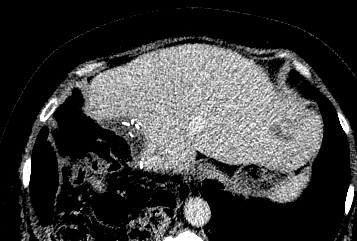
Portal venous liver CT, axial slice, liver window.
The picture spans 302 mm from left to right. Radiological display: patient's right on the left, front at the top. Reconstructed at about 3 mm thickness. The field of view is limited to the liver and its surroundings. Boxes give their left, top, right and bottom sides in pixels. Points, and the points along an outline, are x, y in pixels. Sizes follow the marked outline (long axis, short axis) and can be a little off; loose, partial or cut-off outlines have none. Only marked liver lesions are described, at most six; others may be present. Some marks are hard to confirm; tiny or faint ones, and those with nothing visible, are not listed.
Description: This slice shows a round hypoattenuating lesion in the liver, about 20 by 20 mm. It is hypoattenuating to the liver parenchyma by about 25 HU (65 versus 90 HU). It lies within left=271, top=117, right=294, bottom=140.
Summary: Round hypoattenuating lesion in the liver, 2.0 cm on this slice.